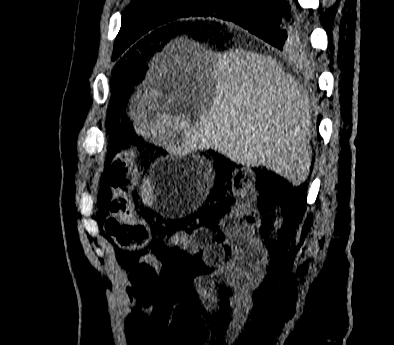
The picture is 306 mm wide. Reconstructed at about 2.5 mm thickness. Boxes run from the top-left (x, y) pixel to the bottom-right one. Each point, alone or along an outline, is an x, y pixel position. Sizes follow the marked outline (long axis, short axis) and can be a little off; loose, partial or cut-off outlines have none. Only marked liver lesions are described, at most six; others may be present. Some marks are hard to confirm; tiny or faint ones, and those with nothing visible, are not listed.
CT abdomen, sagittal reformatted image, liver window, W 160 L 60.
- Findings: This plane shows a large lobulated hypoattenuating mass lesion in the right hepatic lobe.
- Appearance: It is hypoattenuating to the liver parenchyma by about 25 HU (40 versus 65 HU). Its outline is notched, as when neighboring lesions touch.
- Position: It lies at (185, 88).
- Impression: Large lobulated hypoattenuating mass lesion in the right hepatic lobe.